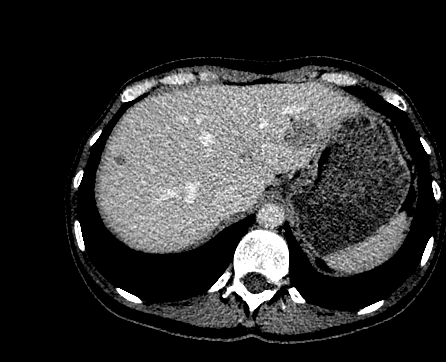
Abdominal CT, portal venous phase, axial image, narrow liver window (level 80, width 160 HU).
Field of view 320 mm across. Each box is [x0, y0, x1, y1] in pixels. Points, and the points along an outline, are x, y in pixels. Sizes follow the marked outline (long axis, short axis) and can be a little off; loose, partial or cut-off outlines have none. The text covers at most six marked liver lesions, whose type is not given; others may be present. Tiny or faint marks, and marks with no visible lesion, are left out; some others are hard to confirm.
Findings: This slice shows two marked liver lesions. (1) Hypoattenuating lesion, 25 by 21 mm, in the left hepatic lobe, outline 301,119 310,120 313,122 317,129 317,135 315,141 309,147 295,148 289,145 285,140 284,135 293,121. (2) Hypoattenuating focal lesion, in the right lobe, at (118, 159). It is larger on the slices below. Lesion 1 measures about 70 HU against about 100 HU in the liver around it.
Summary: Multiple liver lesions in both lobes, up to 2.5 cm here.